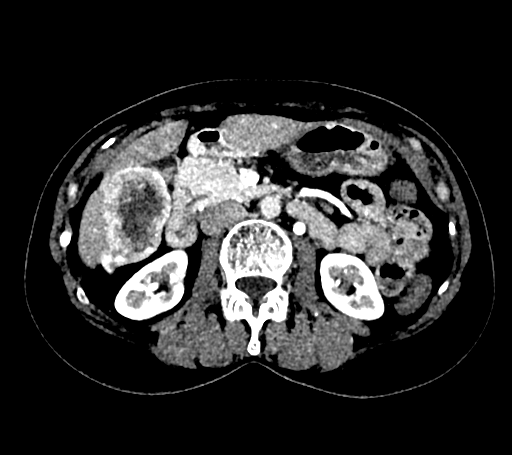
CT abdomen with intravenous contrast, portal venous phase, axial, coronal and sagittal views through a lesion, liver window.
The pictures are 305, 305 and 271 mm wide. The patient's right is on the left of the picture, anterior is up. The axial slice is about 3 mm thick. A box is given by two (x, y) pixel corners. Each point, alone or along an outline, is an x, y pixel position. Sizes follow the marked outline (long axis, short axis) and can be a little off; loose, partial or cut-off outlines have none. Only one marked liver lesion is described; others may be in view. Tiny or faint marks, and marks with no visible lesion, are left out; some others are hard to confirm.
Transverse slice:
This slice shows a heterogeneously enhancing lesion in the right lobe. It enhances only in part, measuring from about 30 to 145 HU. Location on the image: (133, 201).
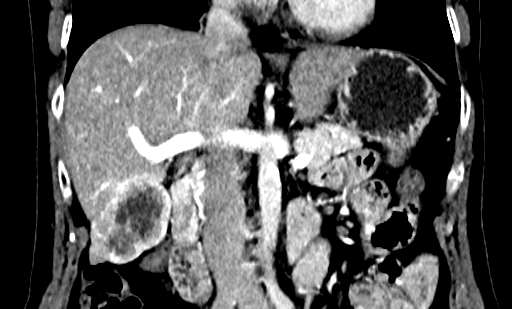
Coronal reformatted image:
52 by 40 mm. It lies within (95, 178)-(169, 258).
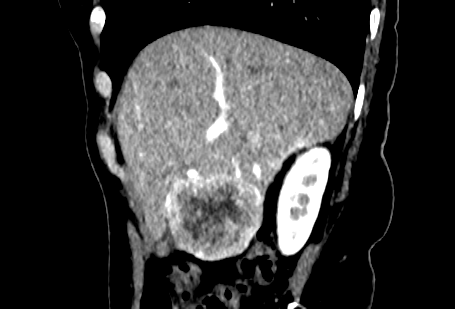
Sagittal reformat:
58 by 52 mm. Location on the image: (168, 178)-(260, 256).
Impression: Heterogeneously enhancing lesion in the right lobe.